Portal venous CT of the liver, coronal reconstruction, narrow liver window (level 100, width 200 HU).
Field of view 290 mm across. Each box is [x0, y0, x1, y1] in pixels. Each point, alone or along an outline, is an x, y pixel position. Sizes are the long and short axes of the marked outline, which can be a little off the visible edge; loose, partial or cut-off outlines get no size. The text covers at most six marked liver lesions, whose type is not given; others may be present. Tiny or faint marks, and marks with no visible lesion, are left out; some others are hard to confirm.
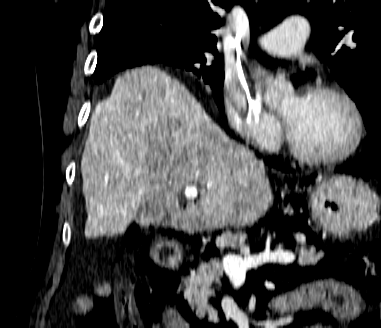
Large lobulated mildly hypoattenuating lesion mainly in the right lobe. It measures about 110 HU against about 125 HU in the liver around it. It may consist of adjoining lesions. It lies at (172, 157).